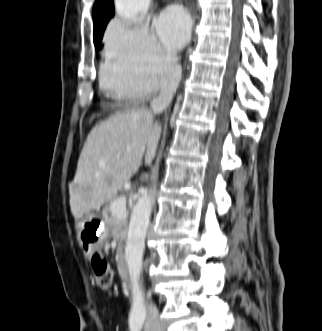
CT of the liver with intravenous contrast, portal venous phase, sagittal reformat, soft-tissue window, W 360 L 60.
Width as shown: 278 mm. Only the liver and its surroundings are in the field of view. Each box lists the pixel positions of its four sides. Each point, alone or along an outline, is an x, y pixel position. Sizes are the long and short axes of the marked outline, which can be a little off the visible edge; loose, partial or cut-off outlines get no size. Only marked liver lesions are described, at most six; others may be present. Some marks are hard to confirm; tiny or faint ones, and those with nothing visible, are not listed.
Two marked liver lesions are seen on this plane. (1) Hypoattenuating lesion, 21 x 17 mm, in the left hepatic lobe, within left=72, top=181, right=92, bottom=203. (2) 8 mm hypoattenuating focal lesion in the liver, within left=105, top=176, right=113, bottom=184. Lesion 2 is too small to characterize. Lesion 1's attenuation is about 105 HU; the adjacent liver is about 125 HU.